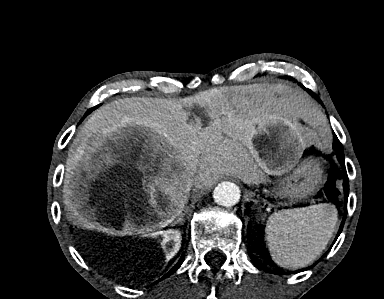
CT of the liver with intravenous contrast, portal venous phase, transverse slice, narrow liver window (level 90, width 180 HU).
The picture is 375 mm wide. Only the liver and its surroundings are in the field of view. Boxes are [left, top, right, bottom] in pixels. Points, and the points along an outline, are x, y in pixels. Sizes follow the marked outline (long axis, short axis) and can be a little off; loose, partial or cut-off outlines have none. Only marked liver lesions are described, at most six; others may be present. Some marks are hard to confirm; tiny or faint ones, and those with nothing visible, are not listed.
Findings: This slice shows three marked liver lesions. (1) Round hypoattenuating mass lesion, 11.6 x 10.5 cm, mainly in the right lobe, within [73, 123, 187, 231]. (2) Poorly enhancing, hypoattenuating mass, 4.9 x 4.8 cm, in the left lobe, within [252, 121, 300, 170]. (3) Hypoattenuating mass, in the left liver lobe, at (197, 115). Lesion 1 is hypoattenuating to the liver parenchyma by about 45 HU (55 versus 100 HU). It enhances only in part, measuring from about 20 to 90 HU.
Impression: Multiple liver lesions in both lobes, up to 11.6 cm here. All are hypoattenuating to the liver.